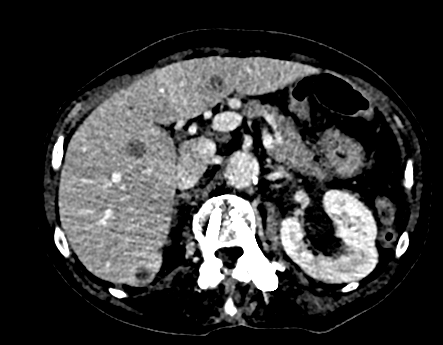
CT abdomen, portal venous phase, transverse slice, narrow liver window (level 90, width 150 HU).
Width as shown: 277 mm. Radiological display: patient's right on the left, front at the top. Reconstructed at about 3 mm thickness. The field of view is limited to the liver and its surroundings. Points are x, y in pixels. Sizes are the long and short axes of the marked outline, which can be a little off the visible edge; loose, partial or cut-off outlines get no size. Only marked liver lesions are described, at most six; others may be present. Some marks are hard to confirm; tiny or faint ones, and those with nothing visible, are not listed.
{"findings": "This slice shows at least three marked liver lesions. (1) Rounded hypoattenuating lesion, 13 by 11 mm, in the right hepatic lobe, at (135, 148). (2) Rounded hypoattenuating focal lesion, 10 by 9 mm, in the left hepatic lobe, at (216, 83). (3) Rounded hypoattenuating, poorly enhancing lesion, 10 by 9 mm, in the right liver lobe, toward the back, at (142, 275).", "appearance": "Lesion 1 is hypoattenuating to the liver parenchyma by about 40 HU (65 versus 105 HU).", "impression": "Multiple liver lesions in both lobes, up to 1.3 cm here. All are hypoattenuating to the liver."}